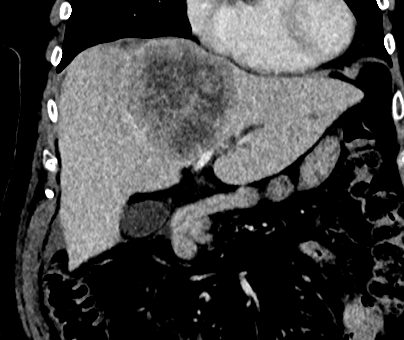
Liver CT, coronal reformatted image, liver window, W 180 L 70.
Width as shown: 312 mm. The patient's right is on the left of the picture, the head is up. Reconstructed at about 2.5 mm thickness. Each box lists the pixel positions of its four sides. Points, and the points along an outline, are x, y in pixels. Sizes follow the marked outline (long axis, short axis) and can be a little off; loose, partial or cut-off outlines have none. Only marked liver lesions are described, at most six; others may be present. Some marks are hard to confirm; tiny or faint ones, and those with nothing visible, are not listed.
This plane shows a rounded hypoattenuating mass lesion mostly in the left hepatic lobe, about 94 by 83 mm. It measures about 50 HU against about 85 HU in the liver around it. Its edge follows (175, 43) (194, 45) (206, 56) (227, 62) (233, 72) (236, 93) (236, 104) (223, 125) (218, 143) (189, 159) (174, 157) (149, 139) (147, 128) (130, 109) (127, 93) (133, 58) (141, 56) (148, 45).